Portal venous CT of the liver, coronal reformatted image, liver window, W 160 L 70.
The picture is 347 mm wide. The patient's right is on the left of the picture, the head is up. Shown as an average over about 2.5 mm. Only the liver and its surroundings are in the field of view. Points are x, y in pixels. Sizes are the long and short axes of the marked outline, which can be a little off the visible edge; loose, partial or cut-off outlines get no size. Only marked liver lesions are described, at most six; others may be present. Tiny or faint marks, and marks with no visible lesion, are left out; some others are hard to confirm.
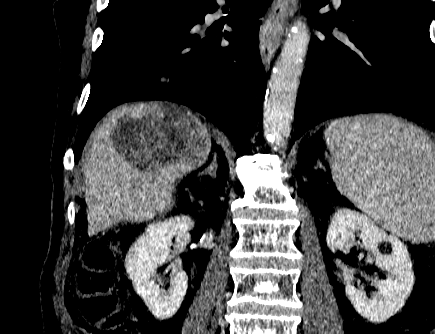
This plane shows a hypoattenuating, poorly enhancing lesion in the right hepatic lobe, subcapsular, about 79 x 55 mm. It is hypoattenuating to the liver parenchyma by about 35 HU (40 versus 75 HU).